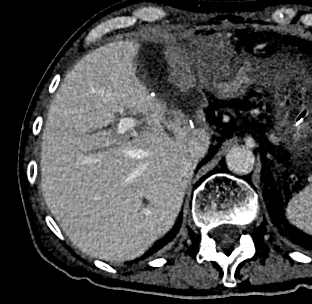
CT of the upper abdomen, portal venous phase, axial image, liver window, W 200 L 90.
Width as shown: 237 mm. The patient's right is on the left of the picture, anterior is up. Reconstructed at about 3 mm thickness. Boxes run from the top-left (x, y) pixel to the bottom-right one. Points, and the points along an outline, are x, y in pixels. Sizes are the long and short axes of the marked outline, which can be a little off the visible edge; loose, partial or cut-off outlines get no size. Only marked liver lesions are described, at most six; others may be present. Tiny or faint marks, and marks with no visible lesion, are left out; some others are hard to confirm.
{"findings": "No focal liver lesion is marked on this slice. Liver attenuation is about 105 HU."}